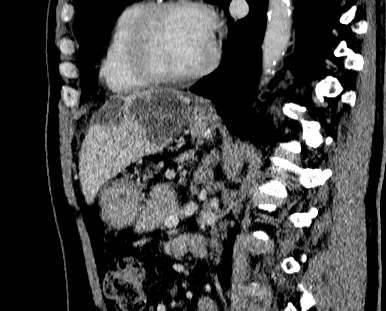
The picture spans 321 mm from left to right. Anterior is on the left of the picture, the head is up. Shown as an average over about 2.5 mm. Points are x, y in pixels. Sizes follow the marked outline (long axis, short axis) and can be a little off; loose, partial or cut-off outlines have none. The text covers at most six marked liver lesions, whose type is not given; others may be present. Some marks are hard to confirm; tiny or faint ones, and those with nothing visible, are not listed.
Liver CT, sagittal reconstruction, liver window.
A hypoattenuating mass is seen in the left liver lobe; it measures about 81 by 52 mm overall on this plane. Its attenuation is about 30 HU; the adjacent liver is about 75 HU. Its outline is notched, as when neighboring lesions touch.